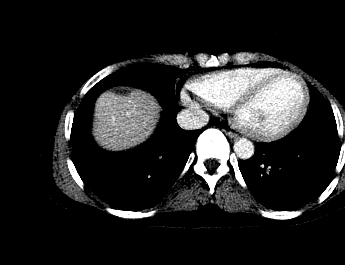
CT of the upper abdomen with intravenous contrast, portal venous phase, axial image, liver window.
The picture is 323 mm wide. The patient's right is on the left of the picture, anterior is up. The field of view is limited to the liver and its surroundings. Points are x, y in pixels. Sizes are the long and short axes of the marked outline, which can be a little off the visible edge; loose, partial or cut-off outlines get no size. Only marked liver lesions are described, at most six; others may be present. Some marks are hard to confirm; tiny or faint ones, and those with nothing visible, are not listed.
This slice shows an oval hypoattenuating, poorly enhancing focal lesion in the right liver lobe, anteriorly, about 15 x 10 mm. It measures about 45 HU against about 115 HU in the liver around it.